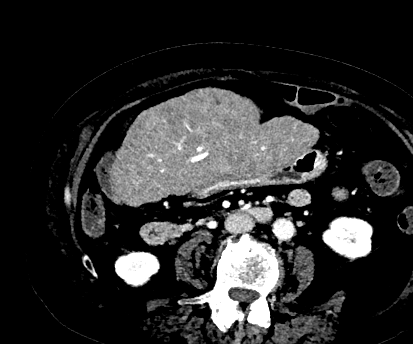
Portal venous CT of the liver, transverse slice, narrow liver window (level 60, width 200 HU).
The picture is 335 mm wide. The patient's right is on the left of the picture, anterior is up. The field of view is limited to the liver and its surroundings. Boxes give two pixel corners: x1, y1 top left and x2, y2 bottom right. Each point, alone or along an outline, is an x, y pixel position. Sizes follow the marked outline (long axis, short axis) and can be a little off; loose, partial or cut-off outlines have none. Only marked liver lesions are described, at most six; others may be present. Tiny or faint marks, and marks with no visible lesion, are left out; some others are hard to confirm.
Description: At least two marked liver lesions are seen on this slice. (1) Mildly hypoattenuating lesion in the liver, at (165, 109). (2) 4 mm hypoattenuating lesion in the left liver lobe, within x1=216 y1=100 x2=219 y2=103. Lesion 2 is too small to characterize. Lesion 1 is hypoattenuating to the liver parenchyma by about 15 HU (60 versus 75 HU).
Conclusion: Multiple liver lesions.